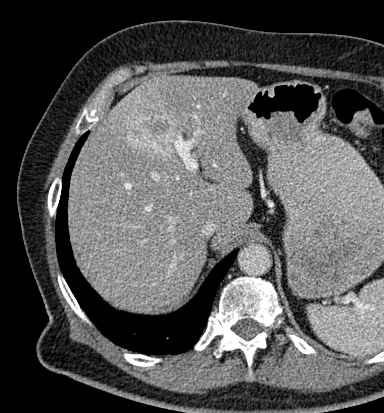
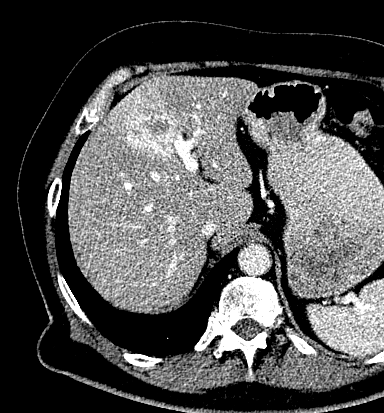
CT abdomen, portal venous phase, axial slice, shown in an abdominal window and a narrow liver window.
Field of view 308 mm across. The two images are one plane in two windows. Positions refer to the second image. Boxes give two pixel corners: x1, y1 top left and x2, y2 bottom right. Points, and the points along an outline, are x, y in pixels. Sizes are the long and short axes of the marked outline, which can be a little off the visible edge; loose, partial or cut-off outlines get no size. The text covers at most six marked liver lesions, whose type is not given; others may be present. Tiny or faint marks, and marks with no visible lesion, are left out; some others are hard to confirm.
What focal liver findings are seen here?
There is a mass with heterogeneous enhancement in the liver.
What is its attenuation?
It ranges from about 65 to 150 HU.
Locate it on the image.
Location on the image: (149, 133).